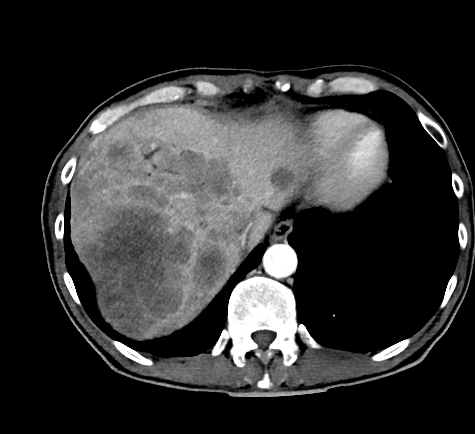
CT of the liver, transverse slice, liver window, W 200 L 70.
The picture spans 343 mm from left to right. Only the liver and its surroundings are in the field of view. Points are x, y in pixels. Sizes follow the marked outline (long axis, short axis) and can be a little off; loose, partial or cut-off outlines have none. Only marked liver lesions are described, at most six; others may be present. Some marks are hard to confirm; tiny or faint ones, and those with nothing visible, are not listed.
This slice shows at least four marked areas, which belong to at least two liver lesions. (1a) Large hypoattenuating part mostly in the right hepatic lobe, at (139, 258). (1b) 24 by 21 mm faintly hypoattenuating part in the right hepatic lobe, at (120, 155). (1c) Faintly hypoattenuating part, in the right hepatic lobe, at (95, 180). (2) 18 by 16 mm round hypoattenuating lesion in the left hepatic lobe, at (282, 178). Part 1a measures about 50 HU against about 85 HU in the liver around it. It is heterogeneous, ranging from about 30 to 80 HU. Its outline is notched, as when neighboring lesions touch.